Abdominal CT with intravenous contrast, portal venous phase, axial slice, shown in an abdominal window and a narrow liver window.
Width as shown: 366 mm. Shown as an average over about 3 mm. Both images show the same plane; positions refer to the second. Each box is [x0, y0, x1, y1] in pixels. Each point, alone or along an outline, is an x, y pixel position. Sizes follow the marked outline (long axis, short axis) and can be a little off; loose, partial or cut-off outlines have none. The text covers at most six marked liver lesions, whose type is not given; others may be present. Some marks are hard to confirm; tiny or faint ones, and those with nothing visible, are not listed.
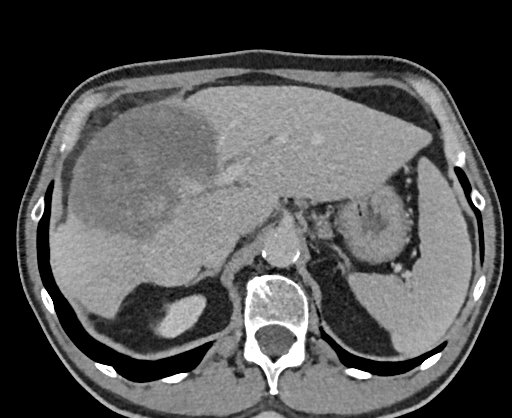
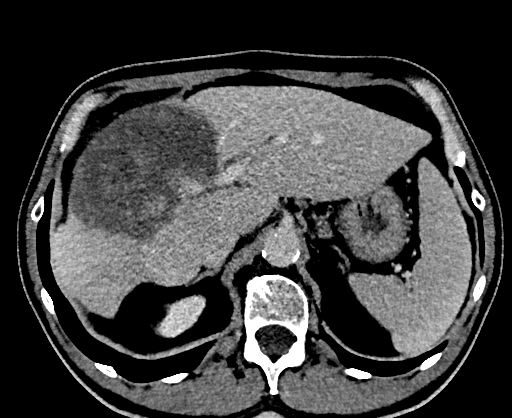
FINDINGS: This slice shows an ovoid hypoattenuating, poorly enhancing mass mainly in the right lobe, about 117 by 82 mm. Its attenuation is about 40 HU; the adjacent liver is about 95 HU. It lies within [71, 103, 216, 242].
IMPRESSION: Ovoid hypoattenuating, poorly enhancing mass mainly in the right lobe, up to 11.7 cm here.